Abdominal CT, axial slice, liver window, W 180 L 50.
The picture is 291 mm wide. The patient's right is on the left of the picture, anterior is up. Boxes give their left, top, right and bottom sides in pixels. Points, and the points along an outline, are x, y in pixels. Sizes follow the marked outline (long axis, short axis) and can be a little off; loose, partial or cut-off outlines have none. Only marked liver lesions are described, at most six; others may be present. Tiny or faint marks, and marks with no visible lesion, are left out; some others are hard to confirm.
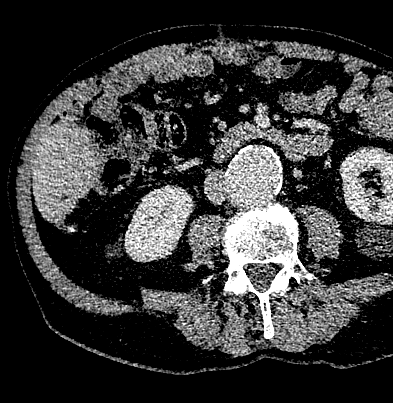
Description: Hypoattenuating lesion in the right lobe, about 4 mm. It is too small to characterize. Position: left=62, top=195, right=66, bottom=199.
Summary: Hypoattenuating lesion, 4 mm, in the right lobe.